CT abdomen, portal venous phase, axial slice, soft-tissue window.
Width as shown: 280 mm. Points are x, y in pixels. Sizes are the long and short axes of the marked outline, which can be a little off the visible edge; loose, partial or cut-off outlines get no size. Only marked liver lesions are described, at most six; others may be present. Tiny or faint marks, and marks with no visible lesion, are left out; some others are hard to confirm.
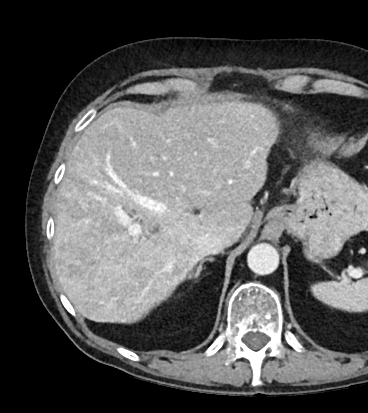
There is a hypoattenuating lesion in the right liver lobe, toward the back. It lies at (73, 270).